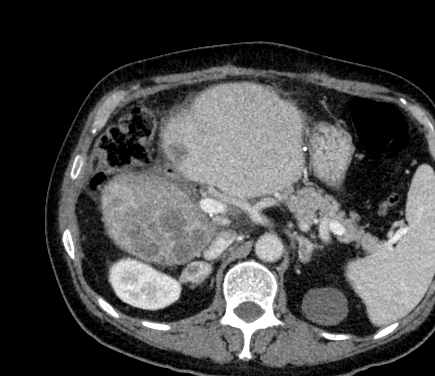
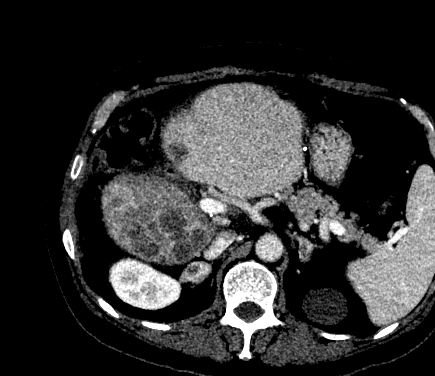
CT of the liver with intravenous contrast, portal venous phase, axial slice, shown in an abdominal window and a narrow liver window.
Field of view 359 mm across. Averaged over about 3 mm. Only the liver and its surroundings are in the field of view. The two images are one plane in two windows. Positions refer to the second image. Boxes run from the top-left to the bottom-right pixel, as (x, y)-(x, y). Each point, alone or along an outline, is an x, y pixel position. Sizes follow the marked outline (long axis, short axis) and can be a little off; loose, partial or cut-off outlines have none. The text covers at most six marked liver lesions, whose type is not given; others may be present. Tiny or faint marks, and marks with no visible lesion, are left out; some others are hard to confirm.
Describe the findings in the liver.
This slice shows at least three marked areas, which belong to at least two liver lesions. (1a) Large hypoattenuating part mainly in the right lobe, at (169, 238). It is larger on the slices above. (2) Round hypoattenuating focal lesion, 18 x 16 mm, in the liver, outline (172, 143) (180, 143) (186, 148) (187, 154) (181, 161) (177, 162) (169, 156) (167, 148). (1b) Hypoattenuating part in the right liver lobe, at (112, 200). This slice passes near its lower end.
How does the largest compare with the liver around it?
Part 1a measures about 65 HU against about 95 HU in the liver around it. It enhances unevenly, from about 40 to 105 HU.